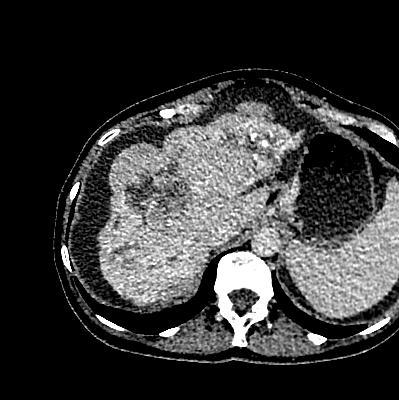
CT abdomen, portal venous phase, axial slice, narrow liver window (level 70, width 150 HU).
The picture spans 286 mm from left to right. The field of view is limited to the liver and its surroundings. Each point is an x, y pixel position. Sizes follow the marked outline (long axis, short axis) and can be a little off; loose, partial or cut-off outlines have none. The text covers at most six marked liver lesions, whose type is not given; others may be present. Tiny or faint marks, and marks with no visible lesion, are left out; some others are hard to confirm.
Four marked liver lesions are seen on this slice. (1) Hypoattenuating mass, mostly in the right hepatic lobe, at (153, 187). (2) Hypoattenuating lesion, in the left hepatic lobe, at (232, 140). (3) Hypoattenuating lesion in the right lobe, at (122, 250). This slice passes near its lower end. (4) Hypoattenuating focal lesion, in the right lobe, at (115, 223). Lesion 1 is hypoattenuating to the liver parenchyma by about 25 HU (70 versus 95 HU). It is partially enhancing, ranging from about 30 to 100 HU.